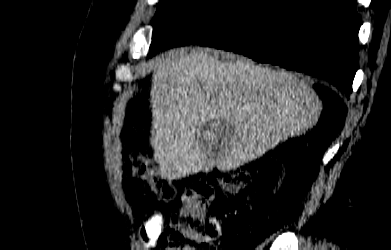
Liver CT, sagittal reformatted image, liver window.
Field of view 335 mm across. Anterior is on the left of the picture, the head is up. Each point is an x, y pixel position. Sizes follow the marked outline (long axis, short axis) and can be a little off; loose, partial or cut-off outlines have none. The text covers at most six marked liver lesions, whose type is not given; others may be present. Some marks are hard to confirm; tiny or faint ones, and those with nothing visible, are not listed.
Description: A hypoattenuating mass is seen in the right hepatic lobe; it measures about 39 by 31 mm on this plane. It measures about 45 HU against about 70 HU in the liver around it.
Impression: Hypoattenuating mass, 3.9 cm, in the right hepatic lobe.